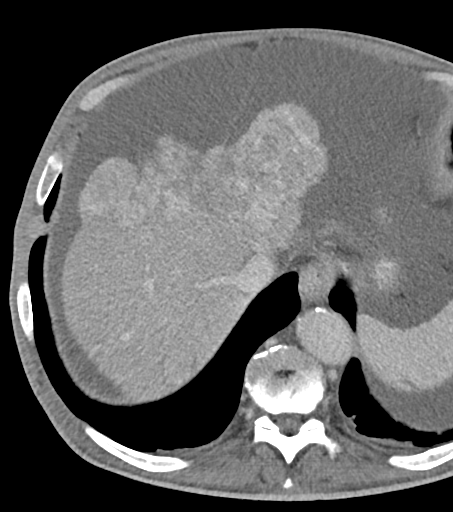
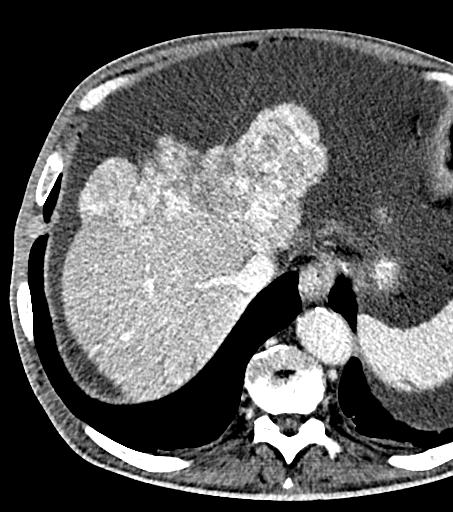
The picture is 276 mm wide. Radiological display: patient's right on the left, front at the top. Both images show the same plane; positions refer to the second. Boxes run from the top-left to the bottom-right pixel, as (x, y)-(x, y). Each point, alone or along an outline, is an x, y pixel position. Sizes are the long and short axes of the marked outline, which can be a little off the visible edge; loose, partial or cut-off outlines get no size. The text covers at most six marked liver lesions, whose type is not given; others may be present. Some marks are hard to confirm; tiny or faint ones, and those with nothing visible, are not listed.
CT of the liver with intravenous contrast, portal venous phase, axial slice, shown in an abdominal window and a narrow liver window.
- Findings: Large lobulated mass with heterogeneous enhancement in the liver.
- Appearance: Its values run from about 55 to 115 HU. Its outline is notched, as when neighboring lesions touch.
- Position: (253, 191).
- Impression: Large lobulated mass with heterogeneous enhancement in the liver on this slice.